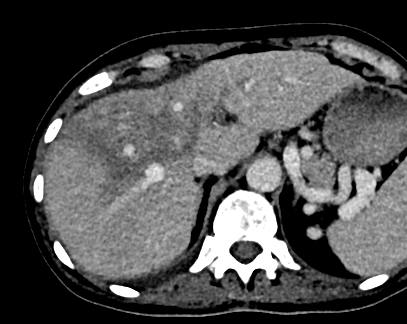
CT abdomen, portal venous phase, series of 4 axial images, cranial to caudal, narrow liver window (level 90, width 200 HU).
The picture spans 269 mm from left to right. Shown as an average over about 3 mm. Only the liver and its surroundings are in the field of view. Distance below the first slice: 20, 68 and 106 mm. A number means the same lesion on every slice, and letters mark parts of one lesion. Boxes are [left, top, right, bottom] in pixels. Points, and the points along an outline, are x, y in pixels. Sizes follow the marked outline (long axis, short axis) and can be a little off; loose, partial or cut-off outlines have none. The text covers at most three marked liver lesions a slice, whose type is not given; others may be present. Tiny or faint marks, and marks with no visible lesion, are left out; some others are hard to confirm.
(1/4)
(1) This slice shows a hypoattenuating lesion mainly in the right lobe, about 9.7 x 6.2 cm. It measures about 75 HU against about 95 HU in the liver around it. It lies within [64, 85, 206, 195].
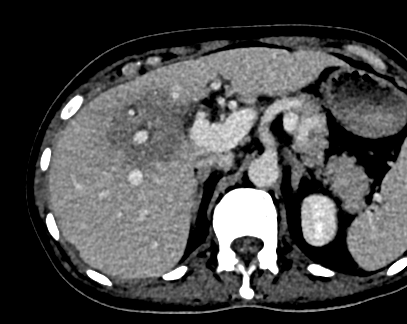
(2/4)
(1) This slice shows a hypoattenuating mass lesion mostly in the right hepatic lobe, about 6.0 x 4.8 cm. It measures about 70 HU against about 100 HU in the liver around it. Position: [105, 89, 190, 167].
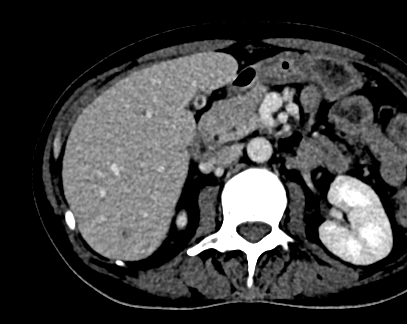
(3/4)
(2) This slice shows a hypoattenuating focal lesion in the right liver lobe, posteriorly, about 0.6 cm. It is too small to characterize. Location on the image: [122, 229, 129, 237].
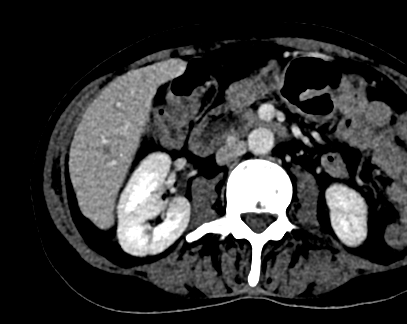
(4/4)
(3) Hypoattenuating lesion in the right liver lobe, about 0.6 cm. At this size it is too small to characterize. Its bounding box is [103, 146, 110, 154].
IMPRESSION: Three marked liver lesions are seen on these slices in the right lobe. The largest spans 102 mm transverse, 77 mm anteroposterior and 59 mm craniocaudal, volume about 150 mL.